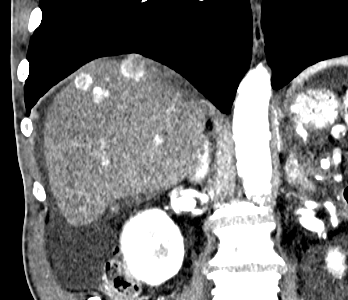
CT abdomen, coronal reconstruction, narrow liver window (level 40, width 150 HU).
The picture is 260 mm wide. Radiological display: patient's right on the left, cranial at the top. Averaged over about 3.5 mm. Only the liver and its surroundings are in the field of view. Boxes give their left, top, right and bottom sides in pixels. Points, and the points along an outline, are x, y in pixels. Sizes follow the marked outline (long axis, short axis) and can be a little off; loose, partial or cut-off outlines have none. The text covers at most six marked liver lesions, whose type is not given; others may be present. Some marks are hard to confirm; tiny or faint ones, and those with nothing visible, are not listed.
FINDINGS: This plane shows three marked areas, which belong to two liver lesions. (1) Hyperattenuating lesion, 20 by 19 mm, in the right lobe, subcapsular, outline (129, 54) (137, 54) (142, 58) (143, 72) (140, 78) (128, 78) (120, 71) (122, 62) (129, 56). (2a) Hyperattenuating part, 15 by 14 mm, in the right liver lobe, outline (77, 74) (89, 74) (92, 77) (92, 83) (88, 87) (88, 89) (77, 89) (75, 82). (2b) Round hyperattenuating part, 13 by 13 mm, in the right hepatic lobe, outline (93, 87) (102, 87) (106, 91) (108, 91) (108, 95) (104, 98) (102, 102) (94, 102). Lesion 1 is hyperattenuating to the liver parenchyma by about 30 HU (75 versus 45 HU).
Conclusion: Multiple liver lesions in the right lobe, up to 2.0 cm here. All are hyperattenuating to the liver.